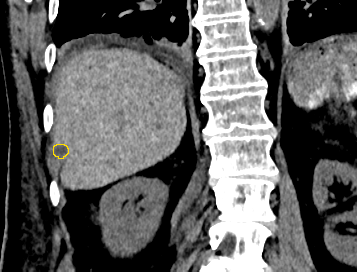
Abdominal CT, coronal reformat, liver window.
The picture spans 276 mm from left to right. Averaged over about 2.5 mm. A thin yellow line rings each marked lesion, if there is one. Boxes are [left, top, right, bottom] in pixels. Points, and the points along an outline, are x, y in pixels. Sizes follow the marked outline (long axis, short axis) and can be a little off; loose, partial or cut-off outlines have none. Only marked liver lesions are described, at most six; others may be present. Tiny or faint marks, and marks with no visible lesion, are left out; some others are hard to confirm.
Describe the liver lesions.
There is a round hypoattenuating lesion in the right lobe, measuring about 1.1 x 1.0 cm.
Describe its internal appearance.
Its attenuation is about 20 HU; the adjacent liver is about 60 HU.